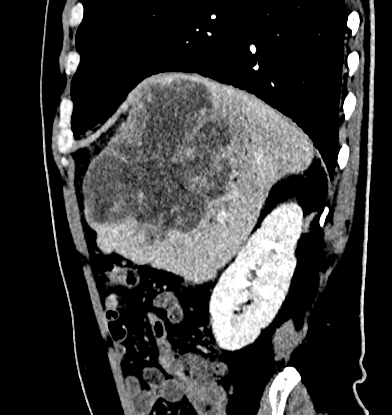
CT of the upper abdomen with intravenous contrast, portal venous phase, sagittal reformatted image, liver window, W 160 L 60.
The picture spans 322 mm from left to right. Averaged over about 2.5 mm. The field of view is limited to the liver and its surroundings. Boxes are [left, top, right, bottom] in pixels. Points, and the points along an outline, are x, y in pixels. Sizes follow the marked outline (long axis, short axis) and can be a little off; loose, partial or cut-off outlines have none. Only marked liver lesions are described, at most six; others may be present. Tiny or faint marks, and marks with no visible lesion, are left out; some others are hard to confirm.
FINDINGS: A large hypoattenuating, poorly enhancing mass is seen mainly in the right lobe. It is hypoattenuating to the liver parenchyma by about 45 HU (35 versus 80 HU). It lies at (175, 162).
Impression: Large hypoattenuating, poorly enhancing mass mainly in the right lobe on this plane.